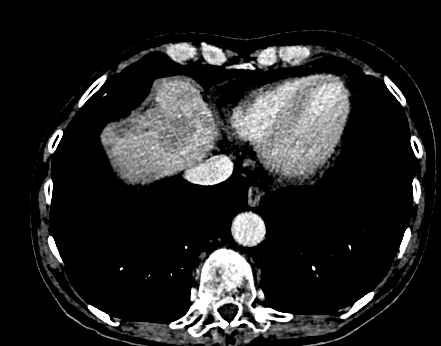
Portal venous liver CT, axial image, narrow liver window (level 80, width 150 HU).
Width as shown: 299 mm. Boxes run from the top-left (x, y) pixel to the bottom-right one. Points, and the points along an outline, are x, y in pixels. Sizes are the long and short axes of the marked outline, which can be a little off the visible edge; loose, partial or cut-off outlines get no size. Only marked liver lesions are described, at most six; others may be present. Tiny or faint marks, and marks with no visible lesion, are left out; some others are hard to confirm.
There is a hypoattenuating focal lesion in the liver. This slice passes near its upper end. It is hypoattenuating to the liver parenchyma by about 20 HU (80 versus 100 HU). Position: (175, 136).